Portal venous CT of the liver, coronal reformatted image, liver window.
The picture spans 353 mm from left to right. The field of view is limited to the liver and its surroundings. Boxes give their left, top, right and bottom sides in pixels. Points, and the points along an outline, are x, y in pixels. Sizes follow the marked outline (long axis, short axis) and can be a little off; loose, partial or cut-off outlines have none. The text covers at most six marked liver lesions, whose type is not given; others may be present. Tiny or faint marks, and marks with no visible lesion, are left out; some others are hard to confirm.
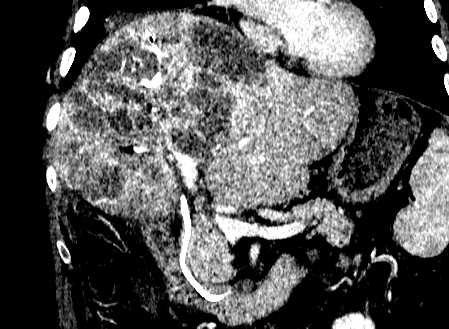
Description: Large lobulated hypoattenuating lesion mainly in the right lobe. It is hypoattenuating to the liver parenchyma by about 30 HU (75 versus 105 HU). It is heterogeneous, ranging from about 30 to 130 HU. It could be a cluster of lesions or two adjacent lesions that have merged. A markedly hyperattenuating focus of over 1000 HU lies within it at (156, 80). Position: (126, 106).
IMPRESSION: Large lobulated hypoattenuating lesion mainly in the right lobe on this plane.